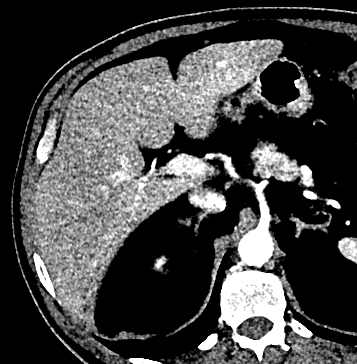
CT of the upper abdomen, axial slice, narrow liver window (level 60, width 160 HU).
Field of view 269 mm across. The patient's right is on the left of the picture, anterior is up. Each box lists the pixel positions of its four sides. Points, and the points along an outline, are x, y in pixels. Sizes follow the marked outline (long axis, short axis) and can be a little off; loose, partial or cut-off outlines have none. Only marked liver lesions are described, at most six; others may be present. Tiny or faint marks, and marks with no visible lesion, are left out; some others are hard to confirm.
- Findings: There is a hypoattenuating lesion in the right hepatic lobe, toward the back, measuring about 0.5 cm. It is too small to characterize.
- Position: It lies within left=84, top=306, right=88, bottom=311.
- Impression: Hypoattenuating lesion in the right hepatic lobe, up to 5 mm here.